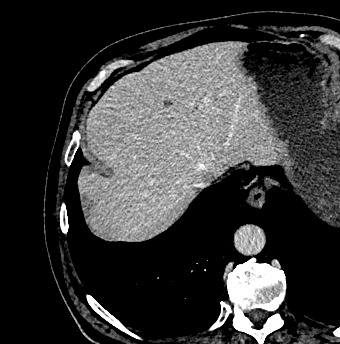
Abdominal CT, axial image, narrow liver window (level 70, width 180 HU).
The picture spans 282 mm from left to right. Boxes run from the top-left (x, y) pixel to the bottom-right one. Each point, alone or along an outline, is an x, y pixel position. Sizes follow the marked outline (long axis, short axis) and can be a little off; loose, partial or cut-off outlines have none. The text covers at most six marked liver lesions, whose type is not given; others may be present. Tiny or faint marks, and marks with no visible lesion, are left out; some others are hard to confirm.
FINDINGS: A hypoattenuating focal lesion is seen in the liver; it measures about 0.6 cm on this slice. Its edge follows 165,101 170,101 171,104 166,106 164,103.
Conclusion: Hypoattenuating focal lesion, 6 mm, in the liver.